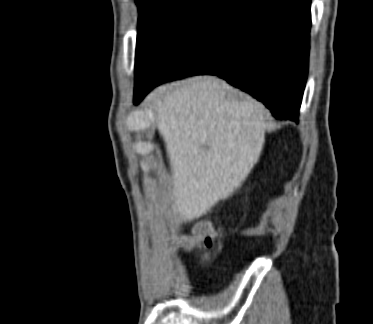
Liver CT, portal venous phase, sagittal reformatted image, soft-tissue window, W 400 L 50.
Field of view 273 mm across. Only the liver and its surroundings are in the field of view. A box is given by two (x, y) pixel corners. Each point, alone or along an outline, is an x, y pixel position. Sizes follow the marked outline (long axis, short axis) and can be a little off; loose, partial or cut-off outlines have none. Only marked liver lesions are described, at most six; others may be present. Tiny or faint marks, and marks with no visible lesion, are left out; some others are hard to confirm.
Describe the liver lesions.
There is a hypoattenuating lesion in the right lobe, measuring about 8 mm. It is too small to characterize.
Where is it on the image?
Location on the image: (200, 143)-(210, 151).